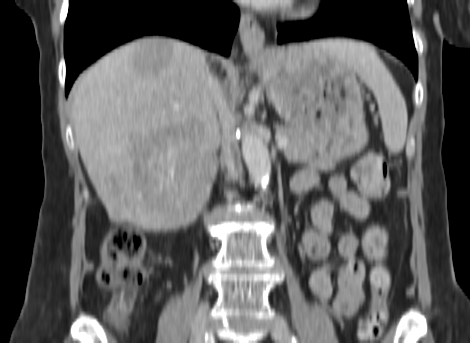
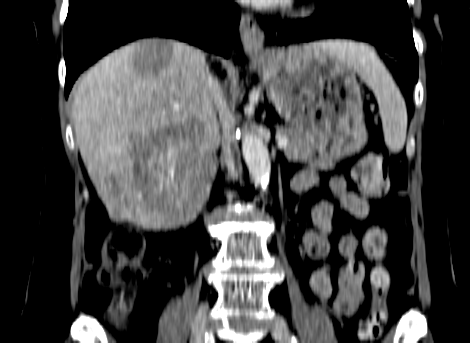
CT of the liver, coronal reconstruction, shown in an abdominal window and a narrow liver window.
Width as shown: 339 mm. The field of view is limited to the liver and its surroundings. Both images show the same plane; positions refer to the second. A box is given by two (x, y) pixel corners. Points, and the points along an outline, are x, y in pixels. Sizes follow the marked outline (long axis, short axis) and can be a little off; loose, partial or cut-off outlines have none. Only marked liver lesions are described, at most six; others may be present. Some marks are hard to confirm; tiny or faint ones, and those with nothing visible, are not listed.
Findings: This plane shows two marked liver lesions. (1) Large hypoattenuating lesion mostly in the right hepatic lobe, at (171, 168). (2) 34 x 29 mm rounded hypoattenuating lesion in the liver, subcapsular, within (130, 38)-(172, 75). Lesion 1 is hypoattenuating to the liver parenchyma by about 20 HU (80 versus 100 HU).
Summary: Multiple liver lesions.